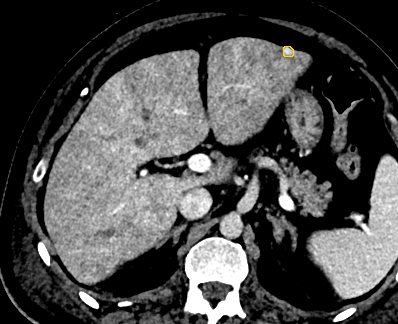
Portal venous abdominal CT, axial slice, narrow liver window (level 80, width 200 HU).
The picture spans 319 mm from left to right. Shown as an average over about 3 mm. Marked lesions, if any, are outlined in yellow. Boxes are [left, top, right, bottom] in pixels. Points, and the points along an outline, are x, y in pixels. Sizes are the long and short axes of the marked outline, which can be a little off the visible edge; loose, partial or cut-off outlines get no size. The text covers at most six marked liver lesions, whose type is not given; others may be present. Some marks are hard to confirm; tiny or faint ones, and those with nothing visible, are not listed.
Findings: A hyperattenuating lesion is seen in the left hepatic lobe; it measures about 9 mm on this slice. At this size it is too small to characterize.
Conclusion: Hyperattenuating lesion in the left hepatic lobe, up to 9 mm here.